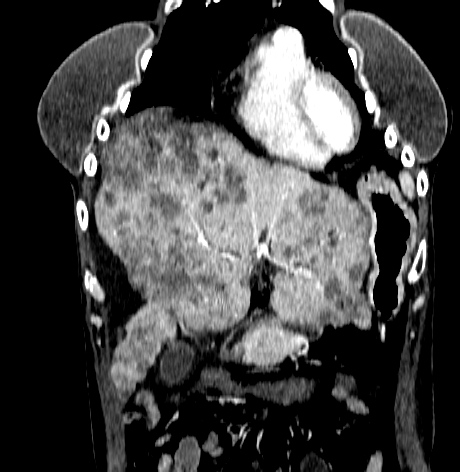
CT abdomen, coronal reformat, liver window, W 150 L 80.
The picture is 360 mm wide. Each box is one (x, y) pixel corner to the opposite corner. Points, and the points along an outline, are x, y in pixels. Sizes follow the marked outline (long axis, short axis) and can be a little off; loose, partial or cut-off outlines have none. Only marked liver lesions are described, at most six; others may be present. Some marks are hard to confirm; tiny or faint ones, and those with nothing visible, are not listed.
{"findings": "There are at least five marked areas on this plane; they are parts of at least three liver lesions. (1a) Large hypoattenuating part mostly in the right hepatic lobe, at (170, 148). (2a) Large mildly hypoattenuating part, in the left hepatic lobe, at (315, 206). (2b) Hypoattenuating part, 58 x 34 mm overall, in the left liver lobe, within (316, 263) to (366, 323). (1b) Mildly hypoattenuating part in the right liver lobe, at (143, 344). (3) Hypoattenuating mass, 44 x 26 mm overall, in the liver, outline 228,163 244,174 245,201 239,203 238,206 232,206 231,203 214,203 212,211 203,211 202,202 204,199 212,198 214,189 223,178 224,166 227,166.", "appearance": "Part 1a's attenuation is about 80 HU; the adjacent liver is about 105 HU. Its attenuation is heterogeneous, from about 50 to 105 HU. It may consist of adjoining lesions.", "impression": "Multiple liver lesions in both lobes. All are hypoattenuating to the liver."}